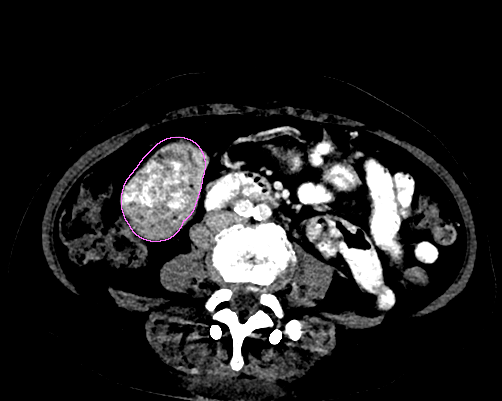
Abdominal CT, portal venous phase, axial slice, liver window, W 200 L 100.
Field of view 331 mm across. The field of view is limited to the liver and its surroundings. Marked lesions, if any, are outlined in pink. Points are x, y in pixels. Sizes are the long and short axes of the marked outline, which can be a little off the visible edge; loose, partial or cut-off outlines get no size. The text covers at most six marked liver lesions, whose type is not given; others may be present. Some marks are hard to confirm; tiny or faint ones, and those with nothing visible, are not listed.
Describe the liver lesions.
Lesion mostly in the right hepatic lobe, about 72 x 48 mm.
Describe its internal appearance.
It enhances unevenly, from about 75 to 190 HU.